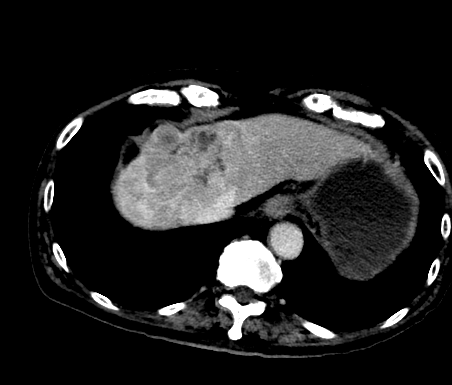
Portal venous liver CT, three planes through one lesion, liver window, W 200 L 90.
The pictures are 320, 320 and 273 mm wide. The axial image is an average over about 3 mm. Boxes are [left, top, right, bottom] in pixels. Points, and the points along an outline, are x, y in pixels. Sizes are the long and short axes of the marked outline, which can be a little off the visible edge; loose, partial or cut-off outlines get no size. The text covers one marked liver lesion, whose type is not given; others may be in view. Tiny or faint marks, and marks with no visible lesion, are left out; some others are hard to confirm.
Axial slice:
Large mass with heterogeneous contrast enhancement in the liver. It ranges from about 70 to 130 HU. Position: (181, 174).
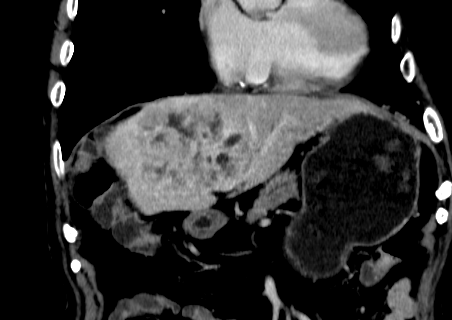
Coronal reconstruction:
Position: (188, 141).
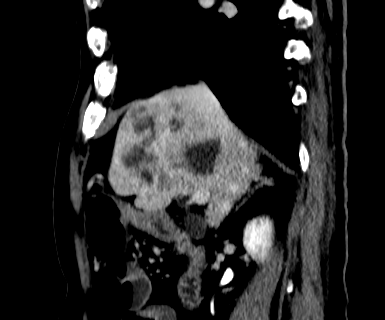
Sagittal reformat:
Position: (174, 144).
IMPRESSION: Large mass with heterogeneous contrast enhancement in the liver.